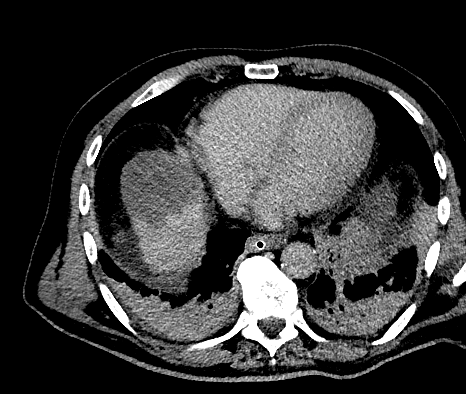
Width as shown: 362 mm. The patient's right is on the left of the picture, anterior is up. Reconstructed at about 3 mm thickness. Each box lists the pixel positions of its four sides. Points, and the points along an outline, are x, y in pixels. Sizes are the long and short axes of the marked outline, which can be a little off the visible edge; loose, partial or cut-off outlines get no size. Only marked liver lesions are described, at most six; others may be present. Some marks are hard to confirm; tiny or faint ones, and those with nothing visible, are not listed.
CT of the upper abdomen, axial slice, narrow liver window (level 60, width 160 HU).
- Findings: A hypoattenuating mass is seen mainly in the right lobe, subcapsular; it measures about 63 x 56 mm on this slice.
- Appearance: Its attenuation is about 45 HU; the adjacent liver is about 70 HU.
- Position: Its bounding box is left=121, top=153, right=200, bottom=226.
- Impression: Hypoattenuating mass mainly in the right lobe, 6.3 cm on this slice.